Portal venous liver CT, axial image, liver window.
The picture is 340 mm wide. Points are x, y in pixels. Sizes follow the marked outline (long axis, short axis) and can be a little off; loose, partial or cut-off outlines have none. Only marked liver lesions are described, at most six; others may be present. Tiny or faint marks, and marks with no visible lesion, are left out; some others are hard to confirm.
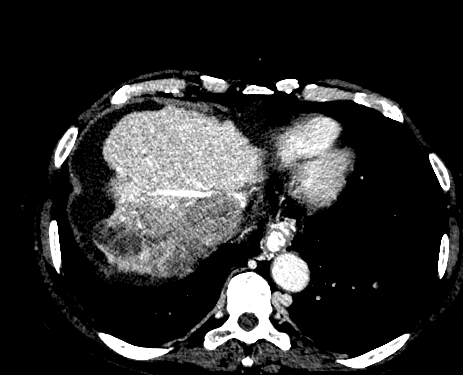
- Findings: There is a large hypoattenuating lesion mostly in the right hepatic lobe.
- Appearance: It measures about 90 HU against about 110 HU in the liver around it. It enhances unevenly, from about 50 to 120 HU.
- Position: (153, 238).
- Impression: Large hypoattenuating lesion mostly in the right hepatic lobe.